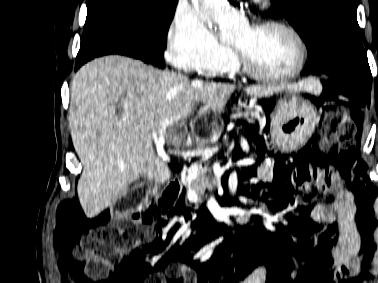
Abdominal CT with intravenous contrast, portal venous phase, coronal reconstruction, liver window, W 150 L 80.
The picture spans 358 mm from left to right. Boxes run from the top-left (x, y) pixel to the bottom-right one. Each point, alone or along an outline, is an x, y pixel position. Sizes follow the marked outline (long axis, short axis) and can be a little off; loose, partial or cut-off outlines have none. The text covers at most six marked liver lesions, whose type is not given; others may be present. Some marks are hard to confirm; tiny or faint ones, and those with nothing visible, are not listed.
On this image: A round hypoattenuating, poorly enhancing lesion is seen in the liver; it measures about 26 x 24 mm on this plane. It measures about 35 HU against about 90 HU in the liver around it. Outline: 202,112 208,112 209,114 211,114 217,125 217,128 213,131 211,136 209,136 208,138 200,138 199,136 197,136 193,128 194,120.
Summary: Round hypoattenuating, poorly enhancing lesion in the liver, 2.6 cm on this plane.